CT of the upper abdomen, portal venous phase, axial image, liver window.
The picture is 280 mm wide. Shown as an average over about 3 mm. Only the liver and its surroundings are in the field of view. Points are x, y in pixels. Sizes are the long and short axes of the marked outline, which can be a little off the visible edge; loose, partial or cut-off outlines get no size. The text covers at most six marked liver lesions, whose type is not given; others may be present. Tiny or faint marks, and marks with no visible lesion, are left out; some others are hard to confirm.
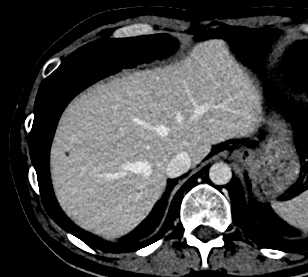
FINDINGS: This slice shows a hypoattenuating lesion in the right hepatic lobe, about 0.5 cm. At this size it is too small to characterize. Location on the image: (67, 153).
IMPRESSION: Hypoattenuating lesion in the right hepatic lobe, up to 5 mm here.